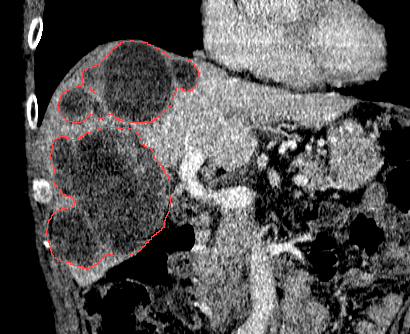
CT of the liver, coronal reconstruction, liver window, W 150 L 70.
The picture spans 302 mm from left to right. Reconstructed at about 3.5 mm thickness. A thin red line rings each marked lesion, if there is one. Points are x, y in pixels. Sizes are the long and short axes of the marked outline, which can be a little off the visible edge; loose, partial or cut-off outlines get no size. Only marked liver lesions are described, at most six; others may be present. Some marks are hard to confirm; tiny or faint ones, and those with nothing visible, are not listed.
This plane shows two marked areas that join into one lesion outside it. (1a) 109 x 98 mm hypoattenuating part in the right hepatic lobe, at (121, 193). (1b) Hypoattenuating part, 106 x 61 mm, mostly in the right hepatic lobe, subcapsular, at (136, 82). Part 1a measures about 35 HU against about 80 HU in the liver around it.